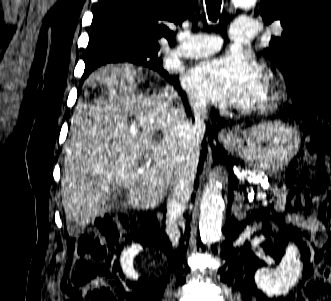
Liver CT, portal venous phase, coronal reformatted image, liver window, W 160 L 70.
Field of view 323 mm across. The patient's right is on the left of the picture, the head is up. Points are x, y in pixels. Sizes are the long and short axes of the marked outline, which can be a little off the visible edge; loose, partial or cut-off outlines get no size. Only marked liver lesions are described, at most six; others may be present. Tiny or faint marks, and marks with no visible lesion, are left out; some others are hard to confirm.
{"findings": "At least five marked liver lesions are seen on this plane. (1) Hypoattenuating focal lesion, 33 by 27 mm, in the right liver lobe, at (147, 83). (2) Rounded hypoattenuating, poorly enhancing lesion, 28 by 24 mm, in the right liver lobe, at (118, 200). (3) Hypoattenuating lesion, 27 by 23 mm, in the right hepatic lobe, subcapsular, at (93, 91). (4) Poorly enhancing, hypoattenuating lesion, 16 by 13 mm, in the right lobe, at (158, 135). (5) 11 by 8 mm ovoid hypoattenuating lesion in the liver, subcapsular, at (177, 103).", "appearance": "Lesion 1 is hypoattenuating to the liver parenchyma by about 65 HU (20 versus 85 HU). It is heterogeneous.", "impression": "Multiple liver lesions, up to 3.3 cm here. All are hypoattenuating to the liver."}